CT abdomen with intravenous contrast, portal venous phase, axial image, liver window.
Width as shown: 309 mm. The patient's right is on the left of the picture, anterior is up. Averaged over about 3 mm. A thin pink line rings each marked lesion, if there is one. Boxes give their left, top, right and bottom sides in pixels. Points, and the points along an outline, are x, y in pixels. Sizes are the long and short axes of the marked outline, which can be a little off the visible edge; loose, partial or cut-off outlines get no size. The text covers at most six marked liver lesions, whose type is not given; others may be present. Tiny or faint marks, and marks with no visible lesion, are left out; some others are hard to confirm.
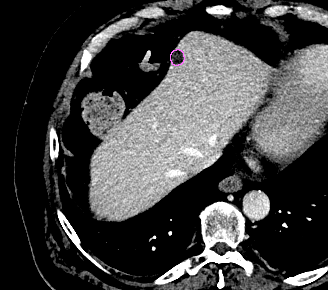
{"findings": "This slice shows a rounded hypoattenuating lesion in the left liver lobe, abutting the liver capsule, about 14 x 12 mm.", "appearance": "It is hypoattenuating to the liver parenchyma by about 75 HU (10 versus 85 HU). It is well circumscribed.", "impression": "Rounded hypoattenuating lesion, 1.4 cm, in the left liver lobe."}